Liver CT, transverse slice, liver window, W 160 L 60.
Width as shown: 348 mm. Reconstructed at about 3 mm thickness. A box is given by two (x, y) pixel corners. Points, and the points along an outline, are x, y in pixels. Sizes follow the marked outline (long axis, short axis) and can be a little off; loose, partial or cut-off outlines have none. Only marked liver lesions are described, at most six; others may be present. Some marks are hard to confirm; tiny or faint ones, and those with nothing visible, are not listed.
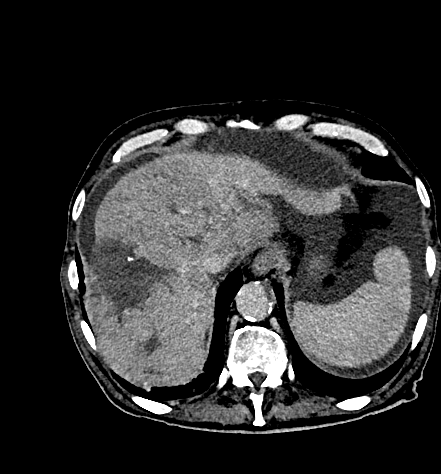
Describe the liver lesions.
There is a large heterogeneous lesion mainly in the right lobe.
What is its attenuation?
It is heterogeneous, ranging from about 20 to 75 HU.
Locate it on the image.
Location on the image: (147, 329).